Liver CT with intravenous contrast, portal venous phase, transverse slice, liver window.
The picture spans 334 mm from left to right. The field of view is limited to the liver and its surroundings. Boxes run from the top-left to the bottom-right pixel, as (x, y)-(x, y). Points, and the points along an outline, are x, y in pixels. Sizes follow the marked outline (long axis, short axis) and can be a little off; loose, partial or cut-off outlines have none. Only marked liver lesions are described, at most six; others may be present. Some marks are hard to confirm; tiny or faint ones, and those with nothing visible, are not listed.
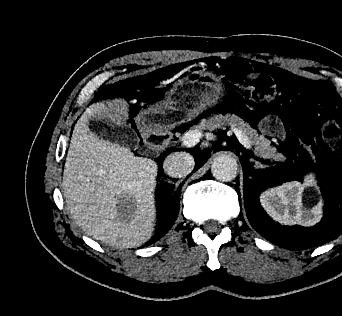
Findings: At least two marked liver lesions are seen on this slice. (1) Ovoid hypoattenuating mass, 3.1 x 2.3 cm, in the right liver lobe, within (114, 193)-(137, 223). (2) Round hypoattenuating focal lesion in the right hepatic lobe, subcapsular, at (116, 110). This slice passes near its lower end. Lesion 1 is hypoattenuating to the liver parenchyma by about 30 HU (60 versus 90 HU).
IMPRESSION: Multiple liver lesions in the right lobe, up to 3.1 cm here.